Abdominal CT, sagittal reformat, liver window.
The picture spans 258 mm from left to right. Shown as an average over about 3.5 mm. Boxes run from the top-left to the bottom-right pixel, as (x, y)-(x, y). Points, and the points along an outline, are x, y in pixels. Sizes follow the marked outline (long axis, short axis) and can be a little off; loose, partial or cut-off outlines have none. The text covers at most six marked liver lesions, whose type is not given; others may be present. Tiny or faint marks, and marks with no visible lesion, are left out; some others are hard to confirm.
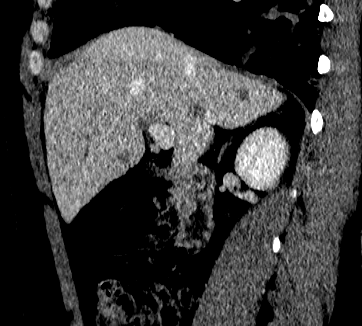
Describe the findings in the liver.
Three focal liver lesions are marked on this plane. (1) Round hypoattenuating lesion, 11 x 9 mm, in the liver, outline (194, 104) (199, 104) (203, 108) (202, 116) (193, 116) (190, 110). (2) 9 mm hypoattenuating focal lesion in the liver, outline (241, 88) (244, 88) (247, 91) (247, 99) (242, 100) (237, 96) (237, 91). (3) Hypoattenuating lesion, 6 mm, in the liver, within (120, 155)-(127, 161). At this size, lesions 2 and 3 are too small to characterize.
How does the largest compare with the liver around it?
Lesion 1 measures about 65 HU against about 100 HU in the liver around it.